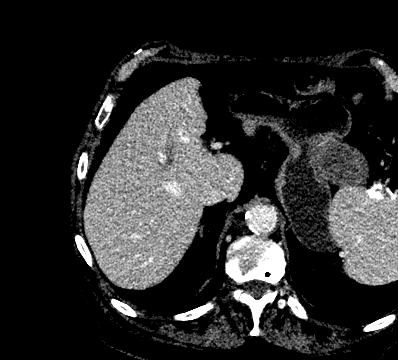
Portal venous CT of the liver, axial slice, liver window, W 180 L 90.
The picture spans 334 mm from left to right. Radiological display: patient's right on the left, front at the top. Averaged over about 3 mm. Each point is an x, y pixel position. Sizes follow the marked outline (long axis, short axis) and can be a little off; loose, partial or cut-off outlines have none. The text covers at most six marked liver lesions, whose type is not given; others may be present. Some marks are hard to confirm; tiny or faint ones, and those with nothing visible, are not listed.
FINDINGS: There is an ovoid poorly enhancing, hypoattenuating mass in the left liver lobe, measuring about 50 x 36 mm. It measures about 55 HU against about 110 HU in the liver around it.
Impression: Ovoid poorly enhancing, hypoattenuating mass, 5.0 cm, in the left liver lobe.